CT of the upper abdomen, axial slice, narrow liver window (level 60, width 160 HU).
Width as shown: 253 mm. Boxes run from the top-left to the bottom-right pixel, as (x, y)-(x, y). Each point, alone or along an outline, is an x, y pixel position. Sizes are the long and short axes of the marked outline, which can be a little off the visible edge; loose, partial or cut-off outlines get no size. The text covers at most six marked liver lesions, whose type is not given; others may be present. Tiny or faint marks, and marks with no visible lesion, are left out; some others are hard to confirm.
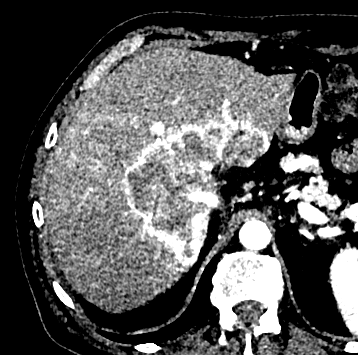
{"findings": "One marked liver lesion appears as two separate parts on this slice. (1a) Large part, in the liver, at (160, 185). (1b) Heterogeneous part, in the left liver lobe, subcapsular, at (241, 152).", "appearance": "Part 1a's attenuation is heterogeneous, from about 40 to 110 HU. It could be a cluster of lesions or two adjacent lesions that have merged."}